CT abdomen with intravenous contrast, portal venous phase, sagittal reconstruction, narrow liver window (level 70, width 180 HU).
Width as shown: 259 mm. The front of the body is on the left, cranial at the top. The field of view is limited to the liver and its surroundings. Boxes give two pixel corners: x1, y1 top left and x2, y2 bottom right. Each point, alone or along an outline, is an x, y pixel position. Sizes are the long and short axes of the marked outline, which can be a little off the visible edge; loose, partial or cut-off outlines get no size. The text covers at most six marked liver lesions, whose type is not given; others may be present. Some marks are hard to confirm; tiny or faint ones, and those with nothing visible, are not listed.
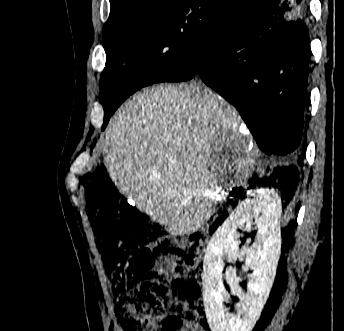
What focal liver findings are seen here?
There is an oval hypoattenuating mass in the right hepatic lobe, toward the back, measuring about 4.5 x 2.8 cm.
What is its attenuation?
It is hypoattenuating to the liver parenchyma by about 30 HU (60 versus 90 HU).
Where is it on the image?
Its bounding box is x1=208 y1=128 x2=244 y2=187.